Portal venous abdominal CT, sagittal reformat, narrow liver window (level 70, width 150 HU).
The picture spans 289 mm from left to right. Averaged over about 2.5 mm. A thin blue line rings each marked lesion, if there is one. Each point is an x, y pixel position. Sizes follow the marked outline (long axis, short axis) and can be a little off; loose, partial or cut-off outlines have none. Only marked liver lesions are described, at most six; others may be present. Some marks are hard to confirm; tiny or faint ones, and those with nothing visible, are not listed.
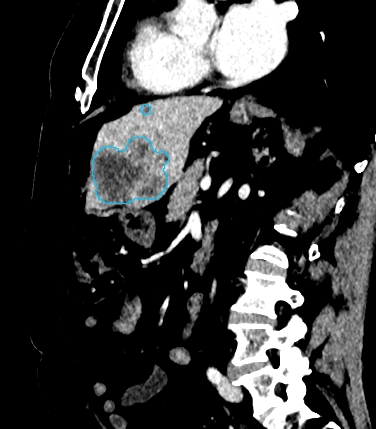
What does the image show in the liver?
Two marked liver lesions are seen on this plane. (1) Hypoattenuating mass, 6.2 x 4.7 cm, in the left hepatic lobe, at (121, 176). (2) 0.7 cm hypoattenuating lesion in the left liver lobe, at (145, 109).
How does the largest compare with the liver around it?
Lesion 1's attenuation is about 55 HU; the adjacent liver is about 95 HU. It enhances only in part, measuring from about 30 to 90 HU.